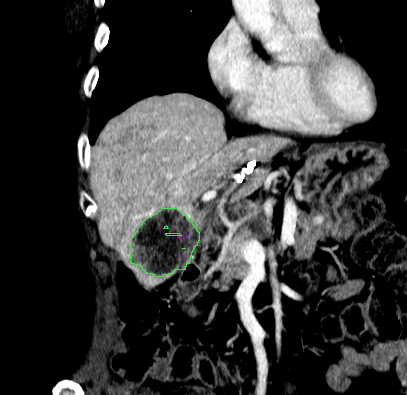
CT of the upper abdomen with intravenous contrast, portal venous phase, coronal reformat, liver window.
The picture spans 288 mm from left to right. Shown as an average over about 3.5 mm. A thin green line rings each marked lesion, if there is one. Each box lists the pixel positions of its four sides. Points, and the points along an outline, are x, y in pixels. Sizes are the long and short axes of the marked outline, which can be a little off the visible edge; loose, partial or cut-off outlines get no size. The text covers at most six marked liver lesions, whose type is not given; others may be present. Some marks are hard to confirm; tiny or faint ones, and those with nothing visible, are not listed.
Findings: A hypoattenuating mass is seen in the right liver lobe; it measures about 52 x 44 mm on this plane. It is hypoattenuating to the liver parenchyma by about 80 HU (50 versus 130 HU). It is partially enhancing, ranging from about 30 to 90 HU.
IMPRESSION: Hypoattenuating mass in the right liver lobe, 5.2 cm on this plane.